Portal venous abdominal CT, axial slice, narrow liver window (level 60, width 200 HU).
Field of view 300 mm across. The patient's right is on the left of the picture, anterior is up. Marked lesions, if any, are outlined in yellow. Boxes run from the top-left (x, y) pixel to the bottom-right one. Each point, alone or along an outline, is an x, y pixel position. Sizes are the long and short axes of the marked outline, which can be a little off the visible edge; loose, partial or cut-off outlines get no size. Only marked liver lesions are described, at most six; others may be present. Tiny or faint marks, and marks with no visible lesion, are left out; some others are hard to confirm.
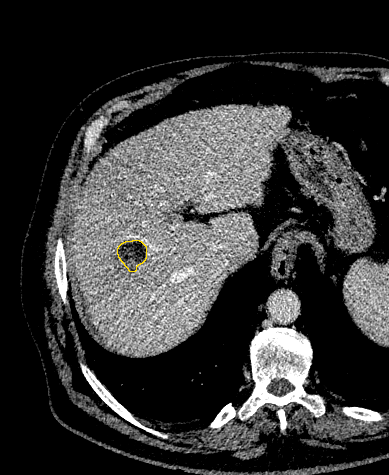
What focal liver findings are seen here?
Round hypoattenuating lesion in the right liver lobe, about 24 by 22 mm.
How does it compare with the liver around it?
Its attenuation is about 0 HU; the adjacent liver is about 75 HU. It is heterogeneous, ranging from about -35 to 55 HU. Its margin is well defined.